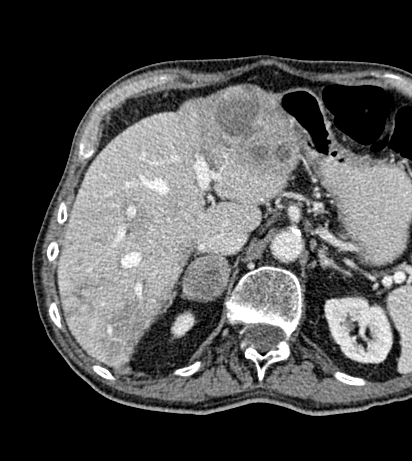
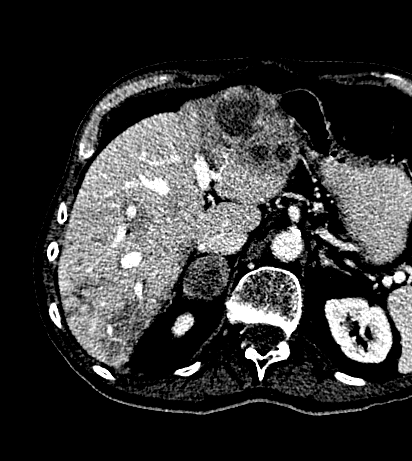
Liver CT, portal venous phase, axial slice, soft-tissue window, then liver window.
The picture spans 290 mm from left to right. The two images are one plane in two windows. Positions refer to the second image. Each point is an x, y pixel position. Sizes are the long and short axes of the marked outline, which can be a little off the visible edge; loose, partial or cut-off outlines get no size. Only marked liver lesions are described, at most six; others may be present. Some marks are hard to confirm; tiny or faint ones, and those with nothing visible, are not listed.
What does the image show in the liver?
A large hypoattenuating lesion is seen in the left lobe.
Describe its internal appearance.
It measures about 60 HU against about 105 HU in the liver around it. It enhances only in part, measuring from about 30 to 100 HU. Its outline is notched, as when neighboring lesions touch.
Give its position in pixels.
Position: (238, 116).